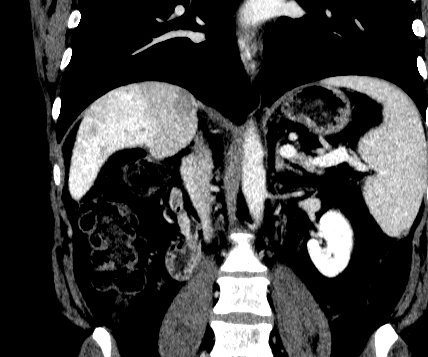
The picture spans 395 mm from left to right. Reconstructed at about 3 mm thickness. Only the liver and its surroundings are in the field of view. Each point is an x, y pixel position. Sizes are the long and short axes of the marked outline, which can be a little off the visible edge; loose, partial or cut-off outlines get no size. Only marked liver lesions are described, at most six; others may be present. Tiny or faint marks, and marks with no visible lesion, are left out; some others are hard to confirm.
Abdominal CT, portal venous phase, coronal reformatted image, liver window.
{"findings": "This plane shows a hypoattenuating lesion in the right hepatic lobe, subcapsular, about 22 by 19 mm.", "appearance": "It is hypoattenuating to the liver parenchyma by about 25 HU (90 versus 115 HU).", "impression": "Hypoattenuating lesion, 2.2 cm, in the right hepatic lobe."}